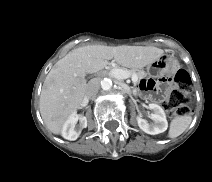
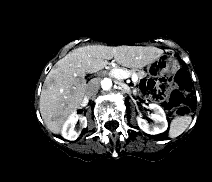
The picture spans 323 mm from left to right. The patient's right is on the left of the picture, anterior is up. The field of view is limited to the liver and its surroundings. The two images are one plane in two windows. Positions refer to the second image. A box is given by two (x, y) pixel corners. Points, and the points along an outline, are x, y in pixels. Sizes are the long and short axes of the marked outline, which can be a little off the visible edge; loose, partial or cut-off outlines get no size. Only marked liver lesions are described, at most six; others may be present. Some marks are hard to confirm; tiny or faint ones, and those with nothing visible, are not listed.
Abdominal CT, portal venous phase, transverse slice, soft-tissue window, then liver window.
Description: Faintly hypoattenuating lesion in the right liver lobe, posteriorly. It is larger on the slices below. Its attenuation is about 95 HU; the adjacent liver is about 110 HU. It lies at (56, 117).
IMPRESSION: Faintly hypoattenuating lesion in the right liver lobe on this slice.